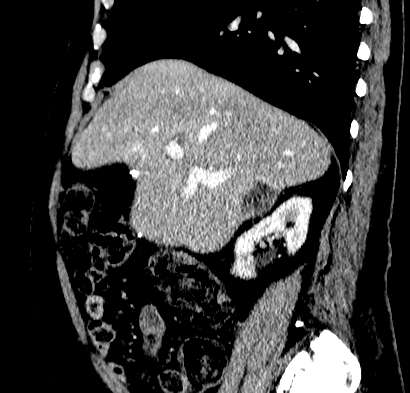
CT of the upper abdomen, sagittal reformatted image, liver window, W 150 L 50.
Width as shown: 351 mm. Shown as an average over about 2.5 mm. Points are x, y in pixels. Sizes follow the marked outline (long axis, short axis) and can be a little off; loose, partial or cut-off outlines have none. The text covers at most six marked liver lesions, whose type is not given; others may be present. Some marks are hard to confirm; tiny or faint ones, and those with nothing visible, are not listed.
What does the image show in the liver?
Hypoattenuating lesion in the right hepatic lobe, subcapsular, about 3.3 x 2.6 cm.
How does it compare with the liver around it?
It measures about 25 HU against about 70 HU in the liver around it.